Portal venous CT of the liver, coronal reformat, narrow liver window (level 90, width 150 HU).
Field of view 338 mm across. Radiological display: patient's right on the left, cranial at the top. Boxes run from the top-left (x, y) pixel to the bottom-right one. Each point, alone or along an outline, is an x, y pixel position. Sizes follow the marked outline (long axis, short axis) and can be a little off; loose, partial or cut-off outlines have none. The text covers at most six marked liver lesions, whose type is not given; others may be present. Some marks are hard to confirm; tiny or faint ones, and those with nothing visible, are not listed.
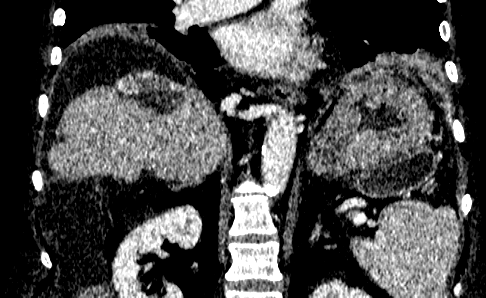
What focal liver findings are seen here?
Hypoattenuating lesion in the right liver lobe, about 49 by 27 mm.
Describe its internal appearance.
Its attenuation is about 60 HU; the adjacent liver is about 95 HU. It enhances only in part, measuring from about 25 to 110 HU.
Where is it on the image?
Location on the image: (117, 72) to (184, 114).